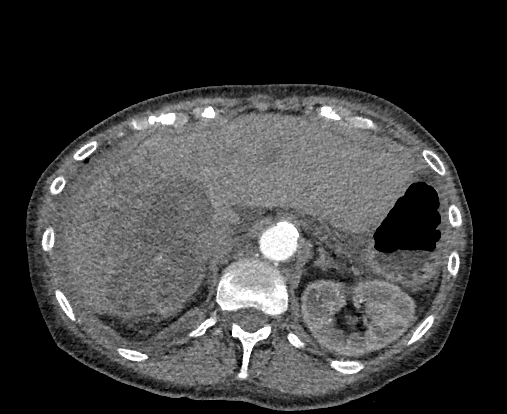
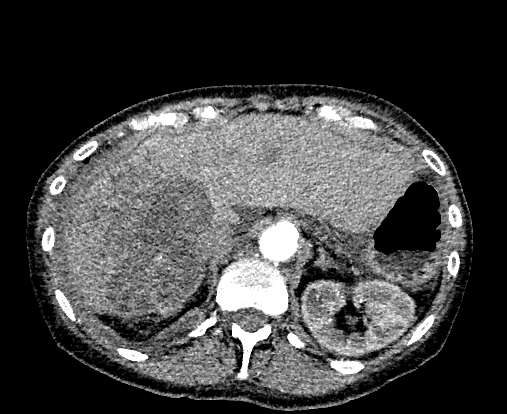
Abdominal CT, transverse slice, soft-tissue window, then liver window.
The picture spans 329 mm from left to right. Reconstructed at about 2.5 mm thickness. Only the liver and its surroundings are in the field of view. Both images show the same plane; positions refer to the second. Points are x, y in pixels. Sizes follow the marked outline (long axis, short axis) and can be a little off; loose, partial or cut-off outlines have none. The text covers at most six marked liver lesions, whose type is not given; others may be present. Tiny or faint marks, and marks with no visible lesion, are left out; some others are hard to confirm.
Description: A large mass lesion is seen mostly in the right hepatic lobe. It lies at (156, 218).
Impression: Large mass lesion mostly in the right hepatic lobe on this slice.